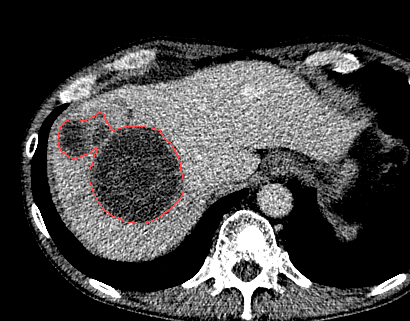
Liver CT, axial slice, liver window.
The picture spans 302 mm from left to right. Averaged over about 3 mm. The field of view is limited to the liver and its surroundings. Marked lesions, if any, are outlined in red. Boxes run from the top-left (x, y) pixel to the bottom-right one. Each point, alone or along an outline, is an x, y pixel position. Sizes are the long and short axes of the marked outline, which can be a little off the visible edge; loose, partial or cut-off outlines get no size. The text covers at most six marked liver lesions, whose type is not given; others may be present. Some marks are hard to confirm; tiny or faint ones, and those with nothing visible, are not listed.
There is a hypoattenuating mass mostly in the right hepatic lobe, measuring about 102 x 70 mm. It is hypoattenuating to the liver parenchyma by about 50 HU (30 versus 80 HU).